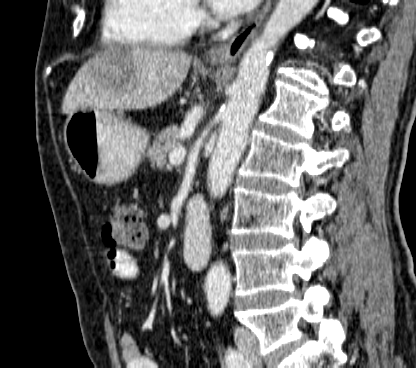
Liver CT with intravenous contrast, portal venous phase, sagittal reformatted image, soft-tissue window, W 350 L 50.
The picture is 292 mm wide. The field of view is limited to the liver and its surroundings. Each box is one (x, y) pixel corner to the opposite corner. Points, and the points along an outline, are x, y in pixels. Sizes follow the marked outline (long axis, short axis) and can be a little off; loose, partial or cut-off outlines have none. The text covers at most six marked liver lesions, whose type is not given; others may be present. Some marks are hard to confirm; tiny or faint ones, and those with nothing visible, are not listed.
- Findings: There is a hypoattenuating mass lesion in the left hepatic lobe, measuring about 3.9 x 3.8 cm.
- Appearance: Its attenuation is about 70 HU; the adjacent liver is about 110 HU.
- Position: Its edge follows 111,44 125,44 129,46 140,68 140,76 136,88 129,96 124,96 123,98 108,96 107,93 101,91 96,86 89,74 88,65 91,60.
- Impression: Hypoattenuating mass lesion in the left hepatic lobe, up to 3.9 cm here.